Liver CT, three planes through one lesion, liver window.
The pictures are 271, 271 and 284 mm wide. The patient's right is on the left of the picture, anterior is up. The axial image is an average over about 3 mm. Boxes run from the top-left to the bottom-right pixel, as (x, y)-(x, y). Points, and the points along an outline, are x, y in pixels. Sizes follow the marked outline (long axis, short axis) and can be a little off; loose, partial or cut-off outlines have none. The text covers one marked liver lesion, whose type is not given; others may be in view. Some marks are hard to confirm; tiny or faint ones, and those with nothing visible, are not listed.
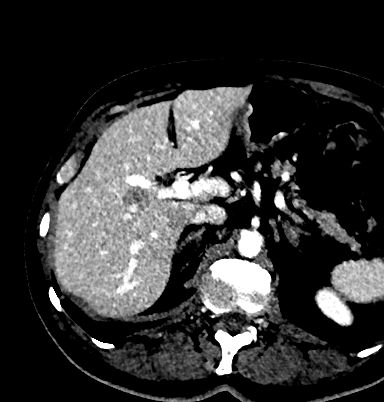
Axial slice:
This slice shows a hypoattenuating lesion in the right hepatic lobe, about 19 by 15 mm. It measures about 85 HU against about 115 HU in the liver around it. Location on the image: (123, 186)-(149, 208).
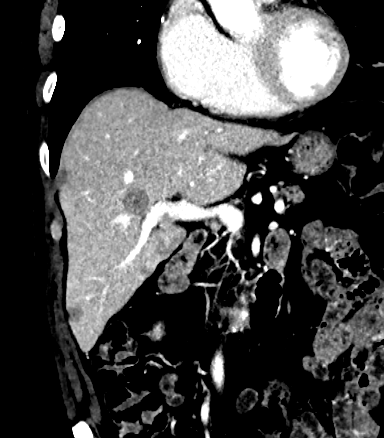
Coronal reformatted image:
21 by 18 mm. Location on the image: (123, 188)-(149, 215).
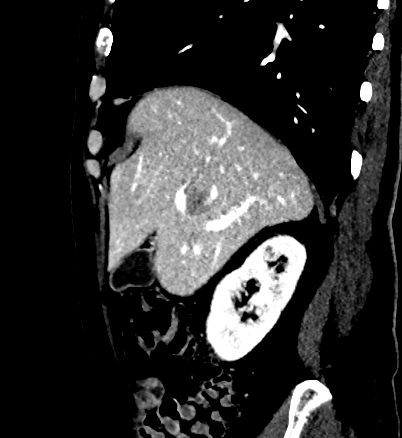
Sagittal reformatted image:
20 by 18 mm. Its bounding box is (186, 188)-(207, 214).
Summary: The lesion spans 19 mm transverse, 16 mm anteroposterior and 20 mm craniocaudal, volume about 3.2 mL.